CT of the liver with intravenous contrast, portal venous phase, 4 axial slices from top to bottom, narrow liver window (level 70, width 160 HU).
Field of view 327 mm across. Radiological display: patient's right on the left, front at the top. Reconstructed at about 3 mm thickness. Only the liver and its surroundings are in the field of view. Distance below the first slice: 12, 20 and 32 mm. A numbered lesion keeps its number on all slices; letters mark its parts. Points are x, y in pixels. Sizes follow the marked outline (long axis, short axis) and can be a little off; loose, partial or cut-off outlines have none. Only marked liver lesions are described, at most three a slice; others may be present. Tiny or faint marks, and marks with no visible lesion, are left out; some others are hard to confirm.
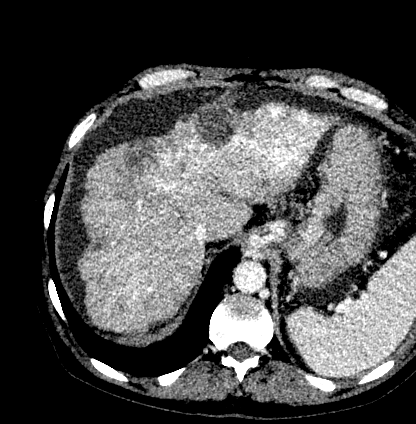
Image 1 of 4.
(1) There is a rounded poorly enhancing, hypoattenuating lesion in the left lobe, measuring about 33 by 31 mm. It measures about 45 HU against about 100 HU in the liver around it.
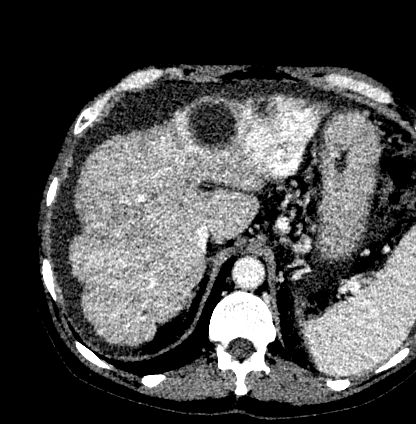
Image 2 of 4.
Two focal liver lesions are marked on this slice. (1) Round hypoattenuating lesion, 42 by 38 mm, in the left hepatic lobe, at (212, 125). (2) Round hypoattenuating lesion in the left lobe, at (263, 108). It is larger on the slices below. Lesion 1 is hypoattenuating to the liver parenchyma by about 80 HU (20 versus 100 HU).
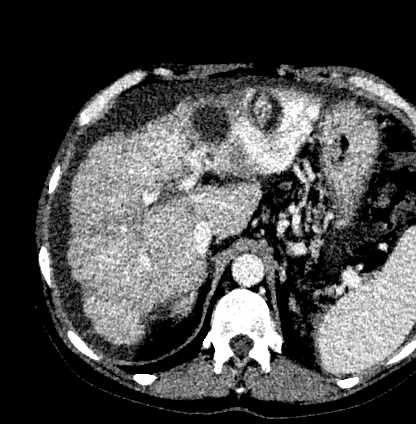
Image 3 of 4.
This slice shows two marked liver lesions. (1) Hypoattenuating mass, 35 by 31 mm, in the left liver lobe, at (211, 124). (2) Hypoattenuating mass lesion, 33 by 26 mm, in the left hepatic lobe, at (265, 111). Lesion 1's attenuation is about 25 HU; the adjacent liver is about 90 HU.
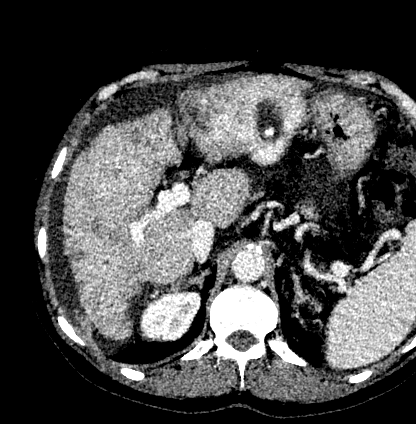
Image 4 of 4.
Two marked liver lesions are seen on this slice. (2) 32 by 20 mm oval hypoattenuating lesion in the left liver lobe, at (269, 121). (3) Hypoattenuating lesion, in the left liver lobe, at (194, 113). Lesion 2 measures about 30 HU against about 105 HU in the liver around it. It is partially enhancing, ranging from about 5 to 130 HU.
IMPRESSION: These slices show three marked liver lesions in the left lobe. The largest has a longest axial diameter of 42 mm over all slices, spans 41 mm from top to bottom and holds about 29 mL.